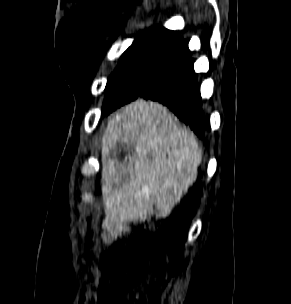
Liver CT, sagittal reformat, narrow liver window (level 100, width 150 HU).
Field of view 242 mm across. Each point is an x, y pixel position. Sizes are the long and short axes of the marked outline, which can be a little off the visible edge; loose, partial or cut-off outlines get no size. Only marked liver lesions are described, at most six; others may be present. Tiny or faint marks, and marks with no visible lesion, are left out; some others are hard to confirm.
Description: A lobulated hypoattenuating lesion is seen in the right liver lobe. Its attenuation is about 80 HU; the adjacent liver is about 105 HU. Its outline is notched, as when neighboring lesions touch. Location on the image: (124, 154).
Conclusion: Lobulated hypoattenuating lesion in the right liver lobe on this plane.